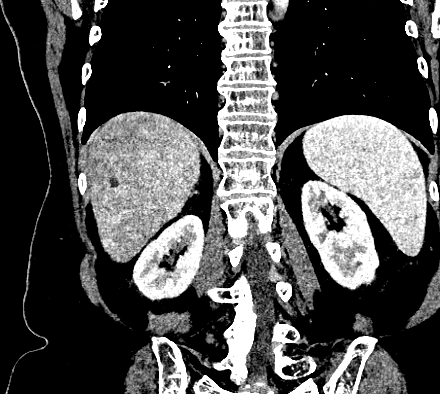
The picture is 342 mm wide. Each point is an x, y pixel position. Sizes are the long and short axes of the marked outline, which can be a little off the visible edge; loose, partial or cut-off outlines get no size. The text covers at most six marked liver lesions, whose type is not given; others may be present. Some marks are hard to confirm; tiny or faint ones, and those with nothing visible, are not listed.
Portal venous CT of the liver, coronal reformatted image, liver window.
A hypoattenuating lesion is seen in the right lobe; it measures about 0.8 x 0.6 cm on this plane. It is too small to characterize. Location on the image: (113, 181).